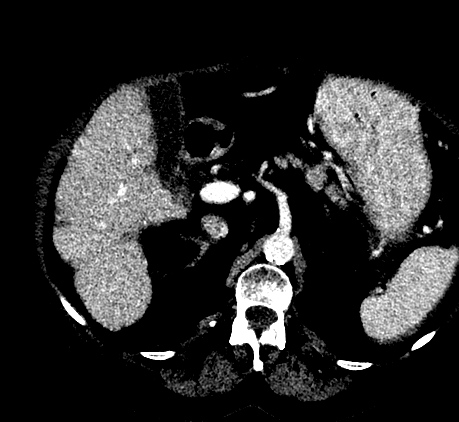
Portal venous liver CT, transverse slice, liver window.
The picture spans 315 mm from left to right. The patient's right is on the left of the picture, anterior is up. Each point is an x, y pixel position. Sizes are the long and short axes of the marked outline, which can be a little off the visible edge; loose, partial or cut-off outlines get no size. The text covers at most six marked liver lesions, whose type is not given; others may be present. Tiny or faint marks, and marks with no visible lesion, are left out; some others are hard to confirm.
- Findings: There is a hypoattenuating lesion in the right lobe.
- Position: (61, 223).
- Impression: Hypoattenuating lesion in the right lobe.